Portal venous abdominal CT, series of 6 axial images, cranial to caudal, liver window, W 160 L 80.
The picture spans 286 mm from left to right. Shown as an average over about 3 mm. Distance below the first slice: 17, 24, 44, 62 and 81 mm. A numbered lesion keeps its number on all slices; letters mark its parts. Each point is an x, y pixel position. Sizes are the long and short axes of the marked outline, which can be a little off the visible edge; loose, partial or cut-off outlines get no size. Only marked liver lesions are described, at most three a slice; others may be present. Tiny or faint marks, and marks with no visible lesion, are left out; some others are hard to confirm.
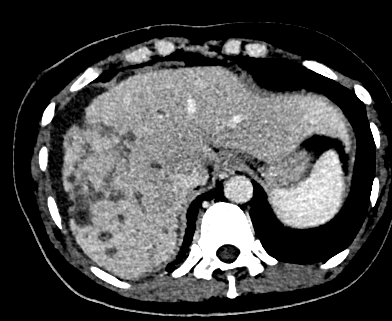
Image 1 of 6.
There are at least eight marked areas on this slice; they are parts of at least five liver lesions. (1a) Large hypoattenuating part, in the right liver lobe, at (81, 177). (1b) Hypoattenuating part, in the right liver lobe, at (121, 144). (2) 0.8 cm hypoattenuating lesion in the right lobe, toward the back, at (112, 251). Lesion 2 is too small to characterize. Part 1a's attenuation is about 65 HU; the adjacent liver is about 100 HU. It is partially enhancing, ranging from about 30 to 105 HU.
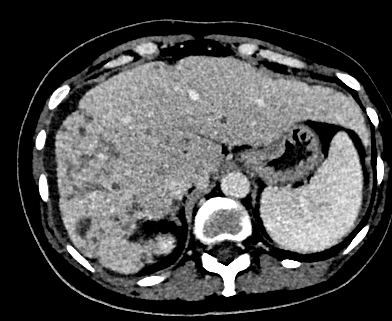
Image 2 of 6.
There are at least eight marked areas on this slice; they are parts of at least seven liver lesions. (1a) Lobulated slightly hypoattenuating part in the right liver lobe, at (75, 169). (3) 1.6 x 1.2 cm ovoid hypoattenuating focal lesion in the right lobe, posteriorly, at (83, 228). (1b) Hypoattenuating part in the right lobe, at (108, 149). Part 1a measures about 85 HU against about 100 HU in the liver around it. It could be a cluster of lesions or two adjacent lesions that have merged.
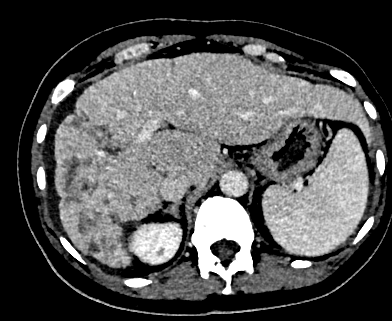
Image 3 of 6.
There are at least eight marked areas on this slice; they are parts of at least seven liver lesions. (1a) Lobulated hypoattenuating part in the right liver lobe, at (74, 183). (1b) Hypoattenuating part in the right lobe, at (102, 134). (3) Hypoattenuating lesion, in the right hepatic lobe, toward the back, at (85, 223). Part 1a measures about 75 HU against about 100 HU in the liver around it. It could be a cluster of lesions or two adjacent lesions that have merged.
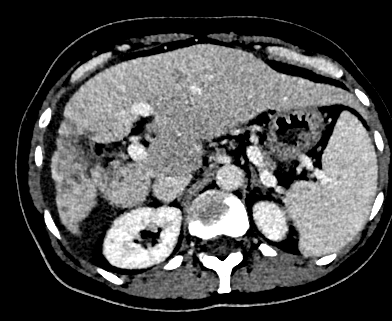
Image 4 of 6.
(1) Lobulated hypoattenuating mass in the right liver lobe. It is hypoattenuating to the liver parenchyma by about 20 HU (80 versus 100 HU). Its outline is notched, as when neighboring lesions touch. It lies at (72, 164).
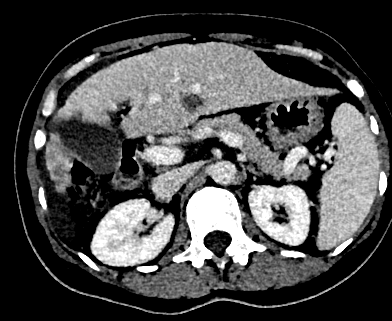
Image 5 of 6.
Two focal liver lesions are marked on this slice. (1) Faintly hypoattenuating lesion in the right liver lobe, at (57, 160). It is larger on the slices above. (4) Round poorly enhancing, hypoattenuating focal lesion, 1.7 x 1.4 cm, in the liver, at (191, 102). Lesion 1's attenuation is about 90 HU; the adjacent liver is about 100 HU.
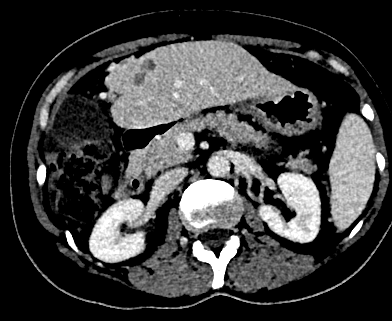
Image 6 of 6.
One marked liver lesion appears as two separate parts on this slice. (5a) 1.0 x 0.8 cm hypoattenuating part in the liver, at (148, 65). (5b) Hypoattenuating part, 0.9 x 0.7 cm, in the liver, at (139, 78). Part 5a measures about 70 HU against about 100 HU in the liver around it.
Impression: The scan holds more than 15 marked liver lesions.